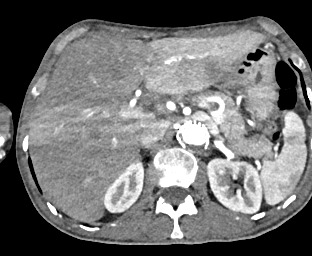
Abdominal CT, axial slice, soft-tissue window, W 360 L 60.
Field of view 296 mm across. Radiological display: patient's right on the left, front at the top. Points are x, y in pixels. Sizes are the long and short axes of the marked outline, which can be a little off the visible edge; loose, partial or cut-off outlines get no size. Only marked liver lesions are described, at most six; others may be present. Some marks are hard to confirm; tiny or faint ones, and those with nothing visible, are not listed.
On this image: A hypoattenuating lesion is seen in the left liver lobe. It is larger on the slices above. Its attenuation is about 70 HU; the adjacent liver is about 100 HU. Position: (212, 69).
IMPRESSION: Hypoattenuating lesion in the left liver lobe on this slice.